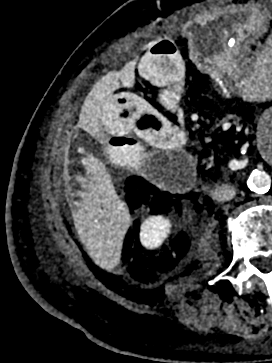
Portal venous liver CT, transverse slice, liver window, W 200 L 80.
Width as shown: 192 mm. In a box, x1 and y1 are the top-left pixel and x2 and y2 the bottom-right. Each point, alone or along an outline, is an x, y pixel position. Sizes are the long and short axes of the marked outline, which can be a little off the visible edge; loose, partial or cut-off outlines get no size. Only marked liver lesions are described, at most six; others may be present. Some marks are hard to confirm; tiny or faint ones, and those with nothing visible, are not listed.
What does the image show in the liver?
This slice shows a hypoattenuating mass in the right hepatic lobe.
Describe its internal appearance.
It measures about 40 HU against about 100 HU in the liver around it. It is partially enhancing, ranging from about 10 to 90 HU.
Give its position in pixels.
Location on the image: (76, 170).